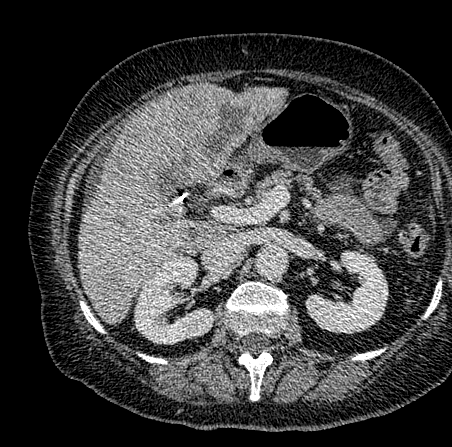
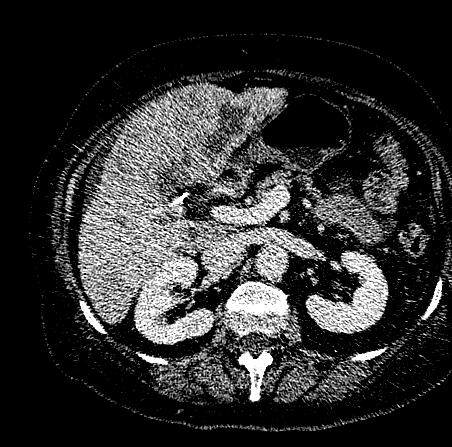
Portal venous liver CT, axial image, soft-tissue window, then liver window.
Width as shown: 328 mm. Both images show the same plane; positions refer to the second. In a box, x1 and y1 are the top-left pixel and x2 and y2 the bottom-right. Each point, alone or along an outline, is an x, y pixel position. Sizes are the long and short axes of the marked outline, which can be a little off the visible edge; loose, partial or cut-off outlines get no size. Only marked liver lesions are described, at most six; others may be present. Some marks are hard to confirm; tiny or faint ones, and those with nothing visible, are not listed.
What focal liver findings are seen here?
There are at least six marked areas on this slice; they are parts of at least five liver lesions. (1a) Lobulated poorly enhancing, hypoattenuating part mainly in the left lobe, at (231, 122). (2) Hypoattenuating, poorly enhancing lesion in the liver, at (170, 180). (1b) Slightly hypoattenuating part, in the right hepatic lobe, at (116, 166). (3) Hypoattenuating, poorly enhancing lesion, in the liver, at (194, 233). (4) 0.9 cm hypoattenuating lesion in the right liver lobe, outline 118,217 124,217 126,219 126,224 124,227 116,224 115,222. (5) 0.5 cm hypoattenuating focal lesion in the liver, within x1=183 y1=157 x2=188 y2=163.
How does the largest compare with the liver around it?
Part 1a's attenuation is about 50 HU; the adjacent liver is about 80 HU. It may consist of adjoining lesions.